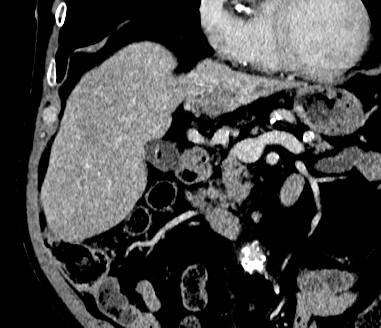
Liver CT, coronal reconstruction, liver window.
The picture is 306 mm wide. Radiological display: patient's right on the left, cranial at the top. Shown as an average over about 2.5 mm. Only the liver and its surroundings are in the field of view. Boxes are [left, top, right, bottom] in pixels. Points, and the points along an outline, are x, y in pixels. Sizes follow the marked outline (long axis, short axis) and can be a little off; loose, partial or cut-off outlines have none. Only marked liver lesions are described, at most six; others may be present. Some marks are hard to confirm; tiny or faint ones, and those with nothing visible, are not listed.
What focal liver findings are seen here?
A round hypoattenuating focal lesion is seen in the liver, abutting the liver capsule; it measures about 29 x 25 mm on this plane.
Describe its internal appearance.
It measures about 55 HU against about 75 HU in the liver around it.
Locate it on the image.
Outline: 214,82 221,83 232,93 232,96 230,104 226,110 220,112 217,115 210,115 207,112 201,110 198,103 203,93 211,83.